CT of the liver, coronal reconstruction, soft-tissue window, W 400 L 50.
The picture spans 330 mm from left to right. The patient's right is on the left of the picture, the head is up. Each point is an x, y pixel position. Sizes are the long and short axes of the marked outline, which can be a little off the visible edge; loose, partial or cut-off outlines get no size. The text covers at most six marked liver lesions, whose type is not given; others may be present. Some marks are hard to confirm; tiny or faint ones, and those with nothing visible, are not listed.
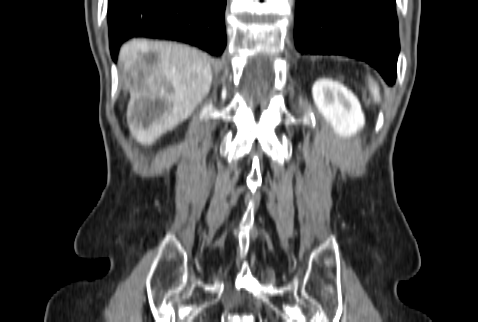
A hypoattenuating lesion is seen in the right lobe; it measures about 53 by 32 mm on this plane. It is hypoattenuating to the liver parenchyma by about 70 HU (70 versus 140 HU). Its attenuation is heterogeneous, from about 30 to 115 HU.